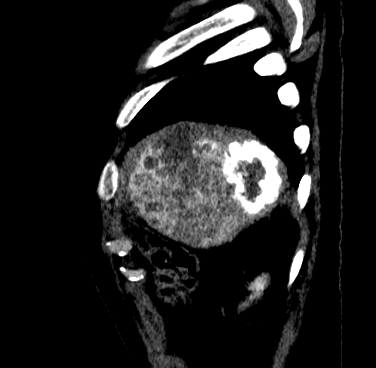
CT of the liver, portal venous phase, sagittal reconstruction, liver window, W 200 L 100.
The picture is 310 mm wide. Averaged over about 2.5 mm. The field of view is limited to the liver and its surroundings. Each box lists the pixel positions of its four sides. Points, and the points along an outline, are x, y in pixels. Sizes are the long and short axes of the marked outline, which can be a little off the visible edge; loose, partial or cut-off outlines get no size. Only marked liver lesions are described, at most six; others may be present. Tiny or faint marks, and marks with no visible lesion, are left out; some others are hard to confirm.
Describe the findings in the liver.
There is a large mass lesion in the right liver lobe, subcapsular.
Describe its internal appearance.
Its attenuation is heterogeneous. A markedly hyperattenuating focus of over 500 HU lies within it at (270, 186).
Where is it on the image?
Location on the image: (220, 178).